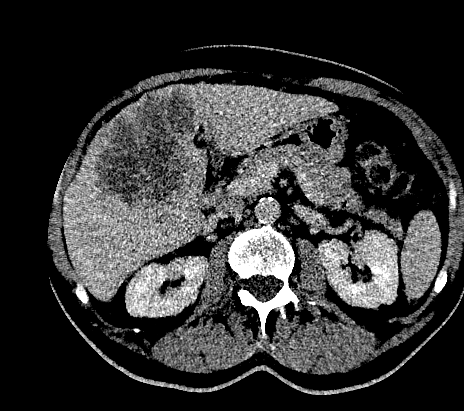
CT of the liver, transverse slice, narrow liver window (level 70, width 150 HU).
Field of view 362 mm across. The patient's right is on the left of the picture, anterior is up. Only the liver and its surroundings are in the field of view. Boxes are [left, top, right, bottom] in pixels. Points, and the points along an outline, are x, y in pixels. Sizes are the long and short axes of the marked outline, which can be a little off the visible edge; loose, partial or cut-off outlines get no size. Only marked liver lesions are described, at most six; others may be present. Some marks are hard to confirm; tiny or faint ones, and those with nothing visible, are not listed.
Findings: A hypoattenuating mass lesion is seen mostly in the right hepatic lobe; it measures about 99 x 77 mm on this slice. Its attenuation is about 40 HU; the adjacent liver is about 75 HU. Outline: 171,92 180,93 189,102 195,124 194,131 178,136 181,155 187,165 183,188 169,203 162,205 151,205 144,200 129,205 113,195 103,193 97,172 101,151 98,144 100,134 117,118 132,116 146,98 161,98.
IMPRESSION: Hypoattenuating mass lesion, 9.9 cm, mostly in the right hepatic lobe.